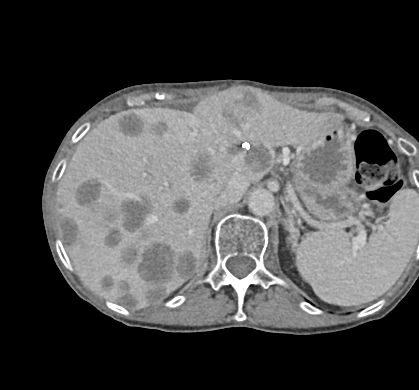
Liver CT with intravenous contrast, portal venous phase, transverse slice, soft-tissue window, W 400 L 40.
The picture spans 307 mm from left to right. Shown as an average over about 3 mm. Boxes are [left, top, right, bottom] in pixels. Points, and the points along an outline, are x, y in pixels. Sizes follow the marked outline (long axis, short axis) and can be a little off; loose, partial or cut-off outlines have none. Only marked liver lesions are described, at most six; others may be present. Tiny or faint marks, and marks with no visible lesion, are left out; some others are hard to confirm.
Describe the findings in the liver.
There are 12 marked areas on this slice; they are parts of seven liver lesions. (1a) Hypoattenuating part, 57 by 45 mm overall, mostly in the right hepatic lobe, outline 154,242 163,243 178,254 190,252 197,261 197,268 190,276 176,277 168,282 165,286 164,296 157,302 151,303 146,298 147,285 140,277 136,265 126,264 122,261 121,255 122,250 126,246 135,245 142,248. (1b) Large hypoattenuating part, in the right hepatic lobe, at (132, 214). (2) Hypoattenuating lesion, in the left liver lobe, at (247, 102). (3) 20 by 17 mm round hypoattenuating, poorly enhancing focal lesion in the liver, within [246, 146, 270, 171]. (4) Hypoattenuating, poorly enhancing lesion in the liver, at (200, 169). It is larger on the slices above. (5a) 20 by 17 mm rounded poorly enhancing, hypoattenuating part mainly in the right lobe, within [119, 114, 144, 135].
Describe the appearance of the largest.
Part 1a's attenuation is about 45 HU; the adjacent liver is about 100 HU. It is partially enhancing, ranging from about 25 to 85 HU. It may consist of adjoining lesions.